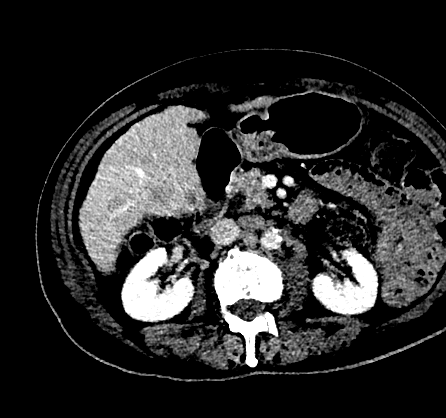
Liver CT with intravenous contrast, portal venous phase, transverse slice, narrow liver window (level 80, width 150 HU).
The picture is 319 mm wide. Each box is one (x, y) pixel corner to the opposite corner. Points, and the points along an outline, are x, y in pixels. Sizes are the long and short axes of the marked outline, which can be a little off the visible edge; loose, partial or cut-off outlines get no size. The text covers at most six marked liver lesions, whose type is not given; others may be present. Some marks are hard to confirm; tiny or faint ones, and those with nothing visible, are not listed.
FINDINGS: This slice shows three marked liver lesions. (1) Hypoattenuating lesion, in the right hepatic lobe, at (161, 195). It is larger on the slices above. (2) 10 by 7 mm oval mildly hypoattenuating lesion in the right liver lobe, within (108, 198) to (120, 209). (3) 8 mm hypoattenuating lesion in the liver, within (187, 194) to (195, 203). At this size, lesion 3 is too small to characterize. Lesion 1 measures about 90 HU against about 110 HU in the liver around it.
Impression: Multiple liver lesions. All are hypoattenuating to the liver.